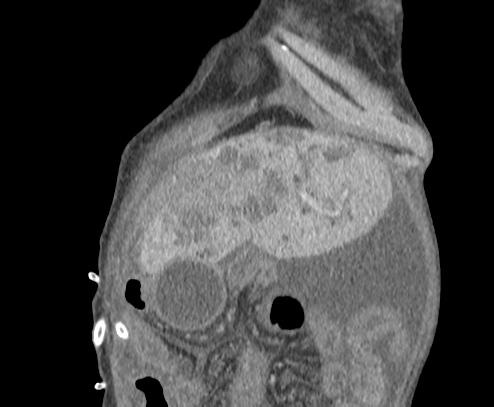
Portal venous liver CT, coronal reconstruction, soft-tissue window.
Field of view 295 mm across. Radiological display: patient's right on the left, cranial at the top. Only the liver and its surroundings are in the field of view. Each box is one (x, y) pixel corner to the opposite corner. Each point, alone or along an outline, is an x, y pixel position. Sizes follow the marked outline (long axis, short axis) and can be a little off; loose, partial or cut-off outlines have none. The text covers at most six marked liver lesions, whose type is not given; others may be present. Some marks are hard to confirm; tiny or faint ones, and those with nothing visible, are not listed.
- Findings: Three focal liver lesions are marked on this plane. (1) Large lobulated hypoattenuating mass lesion, mostly in the left hepatic lobe, at (197, 196). (2) Hypoattenuating focal lesion, in the left lobe, at (281, 138). (3) 1.4 x 1.0 cm ovoid hypoattenuating, poorly enhancing lesion in the left hepatic lobe, outline 333,146 343,146 344,150 338,160 328,161 323,154 326,149.
- Appearance: Lesion 1 is hypoattenuating to the liver parenchyma by about 25 HU (70 versus 95 HU). It shows heterogeneous contrast enhancement, from about 40 to 100 HU. Its outline is notched, as when neighboring lesions touch.
- Impression: Three liver lesions in the left lobe on this plane. All are hypoattenuating to the liver.